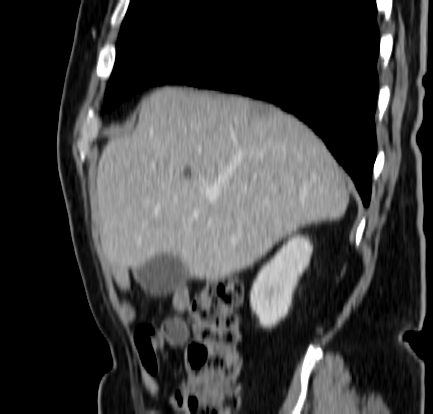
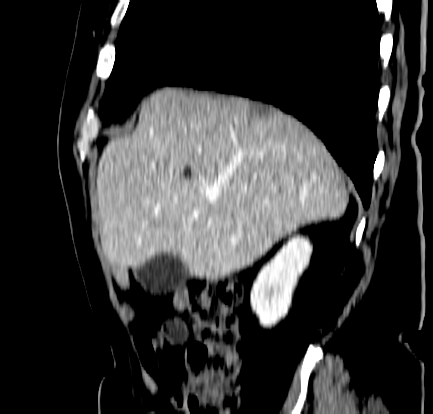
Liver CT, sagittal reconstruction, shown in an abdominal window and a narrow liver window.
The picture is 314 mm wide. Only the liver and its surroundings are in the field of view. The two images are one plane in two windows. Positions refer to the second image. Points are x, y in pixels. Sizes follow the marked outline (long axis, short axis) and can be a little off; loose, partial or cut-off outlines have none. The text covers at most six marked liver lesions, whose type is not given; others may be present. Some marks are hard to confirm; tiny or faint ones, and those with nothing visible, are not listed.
{"findings": "This plane shows two marked liver lesions. (1) Hypoattenuating focal lesion in the right lobe, at (251, 114). (2) 10 x 8 mm hypoattenuating focal lesion in the right lobe, at (187, 174).", "appearance": "Lesion 1's attenuation is about 60 HU; the adjacent liver is about 80 HU.", "impression": "Two liver lesions in the right lobe on this plane."}